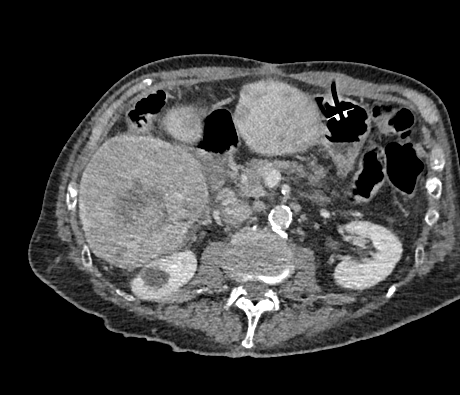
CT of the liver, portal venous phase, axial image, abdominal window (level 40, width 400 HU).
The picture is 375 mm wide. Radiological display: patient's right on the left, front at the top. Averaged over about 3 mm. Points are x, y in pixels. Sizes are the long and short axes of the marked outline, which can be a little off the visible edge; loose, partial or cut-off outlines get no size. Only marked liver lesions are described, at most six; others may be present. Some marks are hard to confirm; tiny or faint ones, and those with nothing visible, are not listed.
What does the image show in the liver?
This slice shows at least four marked liver lesions. (1) Round hypoattenuating mass lesion, 107 x 98 mm, mainly in the right lobe, at (142, 195). (2) Hypoattenuating lesion in the liver, at (190, 122). This slice passes near its lower end. (3) 13 x 10 mm hypoattenuating lesion in the left liver lobe, abutting the liver capsule, at (242, 113). (4) Hypoattenuating lesion, in the left liver lobe, at (281, 138).
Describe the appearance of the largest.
Lesion 1's attenuation is about 80 HU; the adjacent liver is about 105 HU. It shows heterogeneous contrast enhancement, from about 40 to 110 HU.